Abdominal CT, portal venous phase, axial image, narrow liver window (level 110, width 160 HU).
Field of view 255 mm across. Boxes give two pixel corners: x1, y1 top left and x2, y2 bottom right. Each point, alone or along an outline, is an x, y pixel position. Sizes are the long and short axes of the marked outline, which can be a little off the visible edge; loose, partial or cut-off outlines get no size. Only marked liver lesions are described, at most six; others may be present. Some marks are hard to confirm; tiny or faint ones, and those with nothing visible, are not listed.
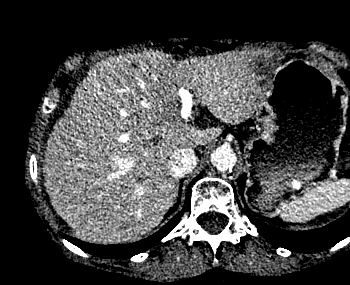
Three focal liver lesions are marked on this slice. (1) 2.4 x 1.8 cm hypoattenuating lesion in the left hepatic lobe, subcapsular, within x1=252 y1=56 x2=279 y2=85. (2) Hypoattenuating lesion, 0.7 cm, in the liver, within x1=152 y1=136 x2=160 y2=144. (3) 0.5 cm hypoattenuating lesion in the liver, within x1=131 y1=63 x2=136 y2=67. Lesions 2 and 3 are too small to characterize. Lesion 1 measures about 70 HU against about 110 HU in the liver around it.